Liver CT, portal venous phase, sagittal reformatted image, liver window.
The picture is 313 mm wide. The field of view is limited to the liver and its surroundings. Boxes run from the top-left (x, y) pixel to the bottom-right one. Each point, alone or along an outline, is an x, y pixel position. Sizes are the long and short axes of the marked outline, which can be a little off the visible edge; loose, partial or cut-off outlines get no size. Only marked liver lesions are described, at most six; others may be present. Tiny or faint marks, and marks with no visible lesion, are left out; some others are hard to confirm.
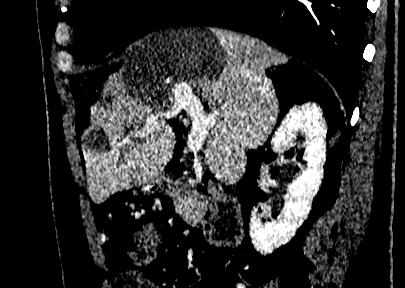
- Findings: This plane shows at least two marked areas that join into one lesion outside it. (1a) 8.4 x 5.4 cm poorly enhancing, hypoattenuating part in the liver, subcapsular, within (121, 27) to (226, 106). (1b) Round poorly enhancing, hypoattenuating part, 2.2 x 2.0 cm, in the liver, within (83, 128) to (109, 152).
- Appearance: Part 1a's attenuation is about 40 HU; the adjacent liver is about 95 HU.